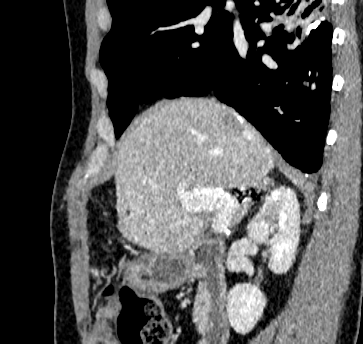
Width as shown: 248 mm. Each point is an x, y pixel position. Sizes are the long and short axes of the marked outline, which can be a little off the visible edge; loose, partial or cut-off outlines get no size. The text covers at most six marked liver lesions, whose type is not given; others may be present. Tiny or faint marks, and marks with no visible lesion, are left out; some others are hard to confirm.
Liver CT with intravenous contrast, portal venous phase, sagittal reformatted image, soft-tissue window.
FINDINGS: This plane shows an oval hypoattenuating lesion in the right lobe, posteriorly, about 18 by 13 mm. Its attenuation is about 85 HU; the adjacent liver is about 115 HU.
IMPRESSION: Oval hypoattenuating lesion, 1.8 cm, in the right lobe.